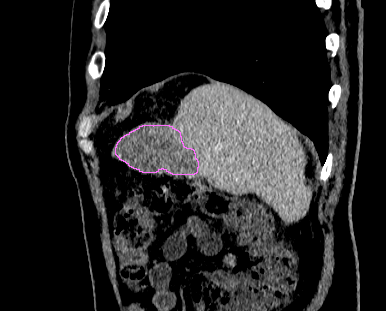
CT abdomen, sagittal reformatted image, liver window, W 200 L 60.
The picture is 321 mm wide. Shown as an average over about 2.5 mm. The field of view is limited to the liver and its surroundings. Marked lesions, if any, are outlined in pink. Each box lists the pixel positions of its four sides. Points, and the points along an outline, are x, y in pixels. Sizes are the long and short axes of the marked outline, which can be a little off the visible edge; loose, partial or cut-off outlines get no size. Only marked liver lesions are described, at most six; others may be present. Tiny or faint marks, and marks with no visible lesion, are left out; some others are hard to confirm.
This plane shows a hypoattenuating mass lesion in the right liver lobe, subcapsular, about 70 by 40 mm. It is hypoattenuating to the liver parenchyma by about 30 HU (50 versus 80 HU).